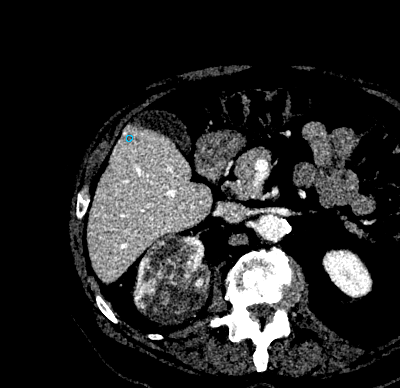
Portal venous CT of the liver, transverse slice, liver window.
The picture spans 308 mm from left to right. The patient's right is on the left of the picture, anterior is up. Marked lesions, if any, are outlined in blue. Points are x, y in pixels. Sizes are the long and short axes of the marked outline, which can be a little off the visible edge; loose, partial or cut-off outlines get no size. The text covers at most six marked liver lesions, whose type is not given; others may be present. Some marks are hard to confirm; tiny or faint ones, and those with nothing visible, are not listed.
Findings: There is a hypoattenuating lesion in the right hepatic lobe, anteriorly, measuring about 0.4 cm. At this size it is too small to characterize.
IMPRESSION: Hypoattenuating lesion in the right hepatic lobe, up to 4 mm here.